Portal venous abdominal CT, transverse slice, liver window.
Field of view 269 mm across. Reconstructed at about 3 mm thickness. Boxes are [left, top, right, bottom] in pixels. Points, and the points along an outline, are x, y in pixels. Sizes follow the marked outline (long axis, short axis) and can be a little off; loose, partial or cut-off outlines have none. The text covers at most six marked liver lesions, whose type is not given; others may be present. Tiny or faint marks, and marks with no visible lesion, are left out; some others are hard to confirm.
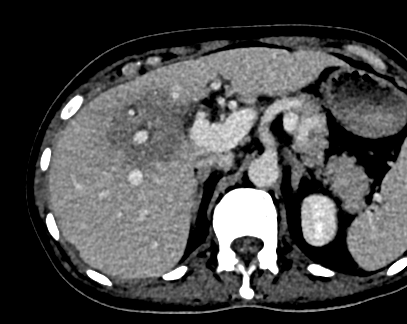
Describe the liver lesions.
A hypoattenuating lesion is seen mostly in the right hepatic lobe; it measures about 60 by 48 mm on this slice.
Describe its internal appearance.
It measures about 70 HU against about 100 HU in the liver around it.
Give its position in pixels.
Location on the image: [105, 89, 190, 167].